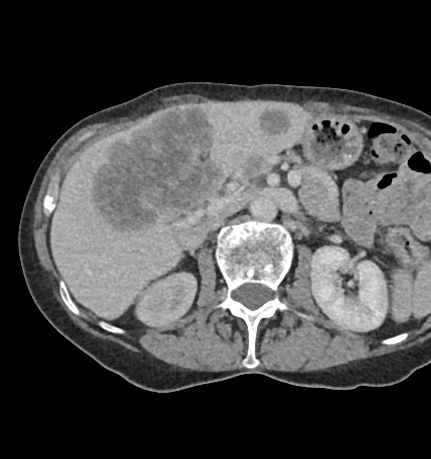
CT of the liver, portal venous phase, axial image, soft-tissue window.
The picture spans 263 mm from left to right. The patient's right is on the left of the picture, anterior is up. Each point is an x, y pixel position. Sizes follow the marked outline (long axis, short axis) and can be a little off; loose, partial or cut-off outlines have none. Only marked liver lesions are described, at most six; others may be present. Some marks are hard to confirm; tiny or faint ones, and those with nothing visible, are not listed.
This slice shows two marked liver lesions. (1) 9.0 x 6.6 cm hypoattenuating, poorly enhancing mass lesion mostly in the right hepatic lobe, at (164, 169). (2) Round poorly enhancing, hypoattenuating focal lesion, 1.9 x 1.8 cm, in the left hepatic lobe, at (273, 122). Lesion 1 is hypoattenuating to the liver parenchyma by about 60 HU (40 versus 100 HU).